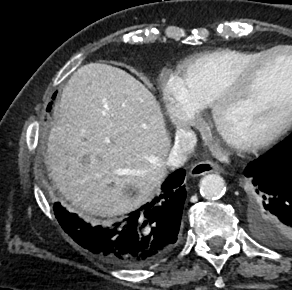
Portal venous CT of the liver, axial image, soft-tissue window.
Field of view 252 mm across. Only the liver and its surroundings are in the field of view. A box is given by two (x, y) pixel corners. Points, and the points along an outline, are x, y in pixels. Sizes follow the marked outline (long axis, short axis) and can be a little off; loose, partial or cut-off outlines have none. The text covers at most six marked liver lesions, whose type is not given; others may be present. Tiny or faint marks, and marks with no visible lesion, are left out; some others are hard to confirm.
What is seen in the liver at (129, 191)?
Poorly enhancing, hypoattenuating lesion in the right hepatic lobe, about 16 x 12 mm. It measures about 45 HU against about 110 HU in the liver around it.
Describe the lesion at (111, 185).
Hypoattenuating lesion in the right liver lobe, about 6 mm. At this size it is too small to characterize.
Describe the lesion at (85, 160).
Hypoattenuating lesion in the right liver lobe, about 10 x 8 mm. It measures about 70 HU against about 110 HU in the liver around it.